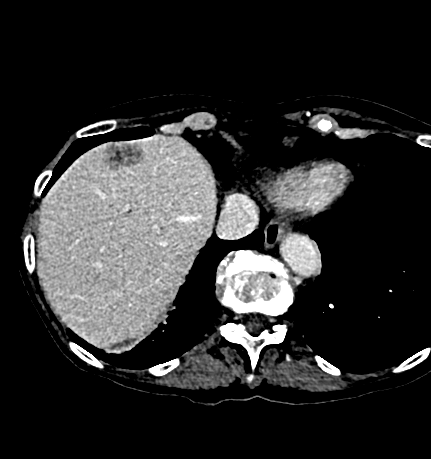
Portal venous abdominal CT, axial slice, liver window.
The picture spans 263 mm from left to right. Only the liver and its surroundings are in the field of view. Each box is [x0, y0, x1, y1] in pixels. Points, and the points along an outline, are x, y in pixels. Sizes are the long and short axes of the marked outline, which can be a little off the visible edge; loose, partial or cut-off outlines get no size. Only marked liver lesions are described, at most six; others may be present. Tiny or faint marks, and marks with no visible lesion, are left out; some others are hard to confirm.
FINDINGS: This slice shows a hypoattenuating lesion in the right hepatic lobe, subcapsular, about 23 by 14 mm. Its attenuation is about 65 HU; the adjacent liver is about 110 HU. Location on the image: [105, 144, 142, 167].
Summary: Hypoattenuating lesion in the right hepatic lobe, 2.3 cm on this slice.